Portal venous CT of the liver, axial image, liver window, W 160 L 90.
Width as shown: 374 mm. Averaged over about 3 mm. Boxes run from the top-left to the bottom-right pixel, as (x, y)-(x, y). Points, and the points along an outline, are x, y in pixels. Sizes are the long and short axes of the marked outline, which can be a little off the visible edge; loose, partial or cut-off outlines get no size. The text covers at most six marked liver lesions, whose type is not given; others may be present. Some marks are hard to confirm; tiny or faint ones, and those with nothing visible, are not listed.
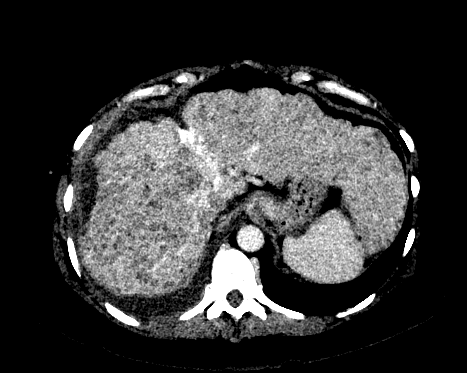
{"findings": "This slice shows at least four marked areas, which belong to at least three liver lesions. (1a) Hypoattenuating part in the liver, at (183, 177). (2) Hypoattenuating focal lesion in the liver, at (217, 200). (3) 1.2 x 0.8 cm hypoattenuating focal lesion in the liver, within (142, 155)-(153, 168). (1b) Hypoattenuating part, 0.7 x 0.5 cm, in the right hepatic lobe, within (144, 186)-(150, 194).", "appearance": "Part 1a is hypoattenuating to the liver parenchyma by about 20 HU (95 versus 115 HU).", "impression": "Multiple liver lesions. All are hypoattenuating to the liver."}